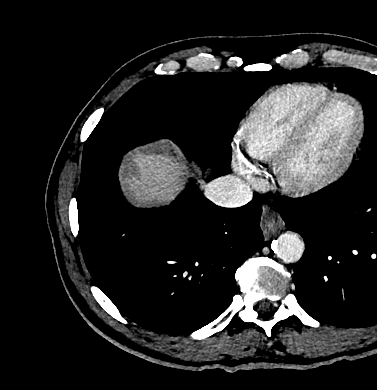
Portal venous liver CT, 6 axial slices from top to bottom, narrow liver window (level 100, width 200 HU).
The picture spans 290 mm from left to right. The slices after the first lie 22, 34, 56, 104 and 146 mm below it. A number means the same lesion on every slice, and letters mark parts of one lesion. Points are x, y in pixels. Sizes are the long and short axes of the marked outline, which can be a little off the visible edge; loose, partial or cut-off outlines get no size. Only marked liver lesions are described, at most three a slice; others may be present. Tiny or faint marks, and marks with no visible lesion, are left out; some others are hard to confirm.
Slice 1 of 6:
(1) Hypoattenuating lesion in the right hepatic lobe. This slice passes near its upper end. It lies at (133, 170).
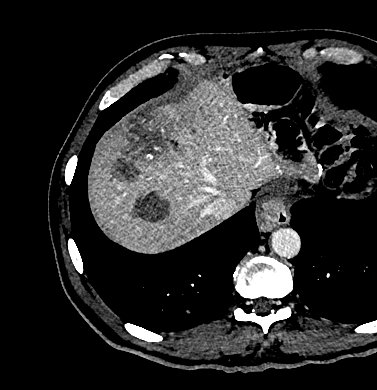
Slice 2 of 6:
Two marked liver lesions are seen on this slice. (1) Large lobulated hypoattenuating lesion, mostly in the right hepatic lobe, at (147, 135). (2) 28 by 23 mm hypoattenuating, poorly enhancing lesion in the right liver lobe, at (151, 207). Lesion 1 is hypoattenuating to the liver parenchyma by about 40 HU (70 versus 110 HU). It enhances unevenly, from about 45 to 105 HU.
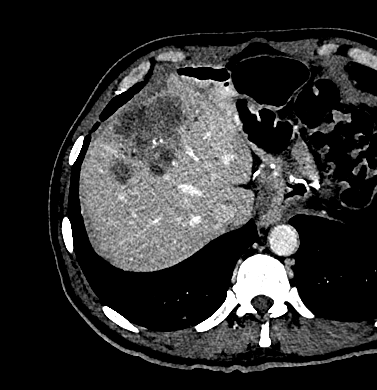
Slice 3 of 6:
One marked liver lesion appears as two separate parts on this slice. (1a) Hypoattenuating part, 62 by 53 mm, mostly in the right hepatic lobe, at (148, 131). (1b) Rounded hypoattenuating part, 19 by 18 mm, in the right liver lobe, at (122, 170). Part 1a measures about 65 HU against about 115 HU in the liver around it.
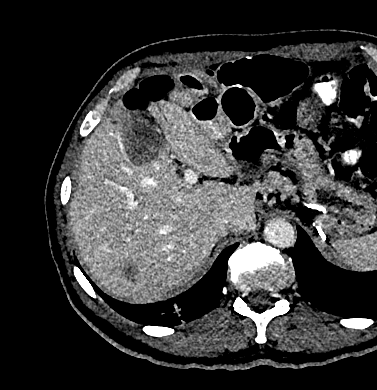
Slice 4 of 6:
This slice shows two marked liver lesions. (1) 42 by 36 mm rounded hypoattenuating lesion mostly in the right hepatic lobe, at (144, 140). (3) Round hypoattenuating focal lesion, 13 by 12 mm, in the right lobe, toward the back, at (130, 271). Lesion 1 measures about 60 HU against about 115 HU in the liver around it.
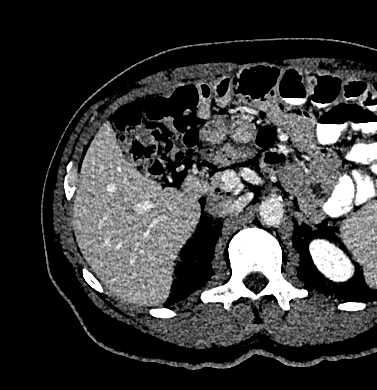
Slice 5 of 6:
No focal liver lesion is marked on this slice. The liver measures about 115 HU.
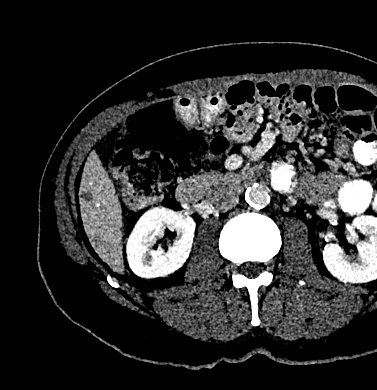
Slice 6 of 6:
(4) There is a hypoattenuating lesion in the right liver lobe, measuring about 9 mm. It lies at (87, 195).
Conclusion: These slices show four marked liver lesions in the right lobe.